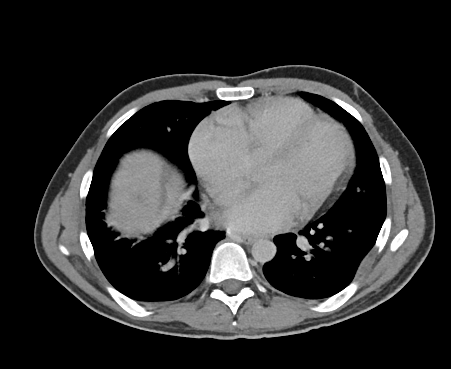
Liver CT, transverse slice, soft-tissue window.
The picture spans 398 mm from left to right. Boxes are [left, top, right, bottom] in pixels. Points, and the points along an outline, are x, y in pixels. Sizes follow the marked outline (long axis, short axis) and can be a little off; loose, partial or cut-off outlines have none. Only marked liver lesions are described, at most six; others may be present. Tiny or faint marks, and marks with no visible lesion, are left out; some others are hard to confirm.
On this image: Lesion in the right hepatic lobe. It is larger on the slices below. Position: (136, 199).
Summary: Lesion in the right hepatic lobe on this slice.